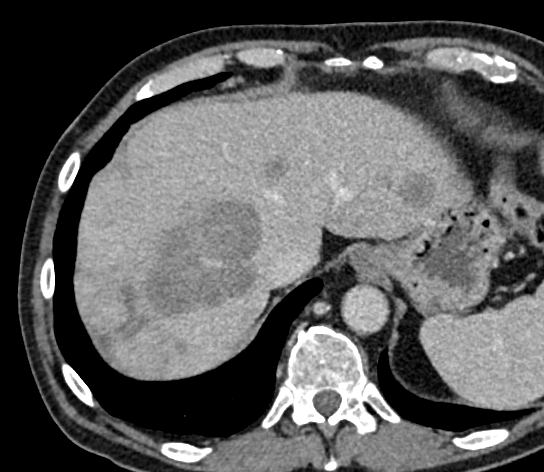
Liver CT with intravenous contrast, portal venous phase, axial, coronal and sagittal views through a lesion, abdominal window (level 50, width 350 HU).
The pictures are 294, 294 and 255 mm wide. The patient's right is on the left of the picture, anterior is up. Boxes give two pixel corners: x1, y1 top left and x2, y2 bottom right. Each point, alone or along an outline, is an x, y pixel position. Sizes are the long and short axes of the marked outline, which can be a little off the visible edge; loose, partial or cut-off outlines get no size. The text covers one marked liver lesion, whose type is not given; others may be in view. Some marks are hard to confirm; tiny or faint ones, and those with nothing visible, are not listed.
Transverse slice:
There is a round poorly enhancing, hypoattenuating lesion in the left liver lobe, measuring about 21 by 20 mm. Its attenuation is about 60 HU; the adjacent liver is about 95 HU. Its outline runs through 416,172 429,176 435,183 434,195 430,203 423,208 416,208 404,203 397,192 405,177.
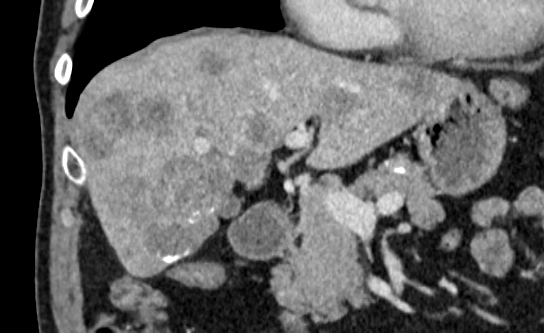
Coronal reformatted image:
22 by 19 mm. Its edge follows 411,67 422,68 430,72 435,78 434,93 427,103 412,103 398,88 398,81 402,77 404,70.
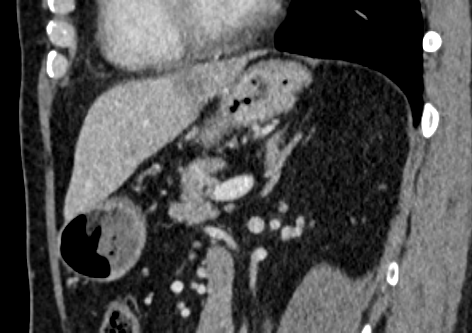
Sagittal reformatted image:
21 by 19 mm. Outline: 187,67 197,68 203,72 208,81 204,97 196,104 188,103 178,97 172,86 173,80 179,70.
Summary: The lesion has a longest axial diameter of 21 mm over all slices, spans 21 mm from top to bottom and holds about 4.1 mL.